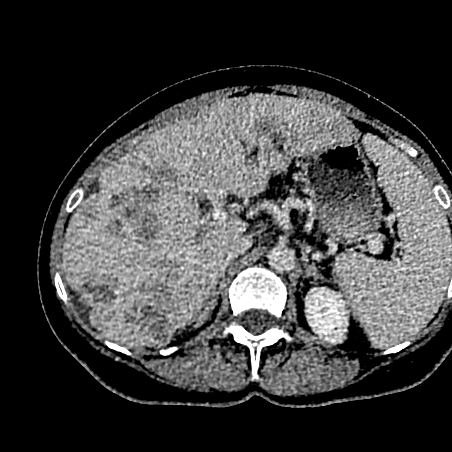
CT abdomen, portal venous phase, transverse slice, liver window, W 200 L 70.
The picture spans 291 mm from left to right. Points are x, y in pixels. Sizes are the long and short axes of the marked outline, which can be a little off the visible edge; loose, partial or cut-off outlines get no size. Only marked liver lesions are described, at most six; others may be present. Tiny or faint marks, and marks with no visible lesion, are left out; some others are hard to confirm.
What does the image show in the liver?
There are four marked areas on this slice; they are parts of three liver lesions. (1) Hypoattenuating lesion, mainly in the right lobe, at (131, 205). (2a) Hypoattenuating part in the right hepatic lobe, at (152, 310). (3) Hypoattenuating mass lesion, in the left lobe, at (276, 137). (2b) Poorly enhancing, hypoattenuating part, 2.2 x 1.7 cm, in the right liver lobe, at (104, 291).
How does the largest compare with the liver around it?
Lesion 1 is hypoattenuating to the liver parenchyma by about 25 HU (70 versus 95 HU). It could be a cluster of lesions or two adjacent lesions that have merged.